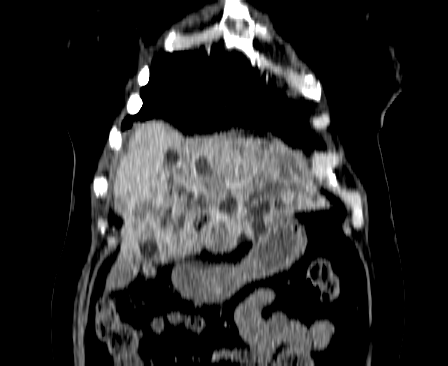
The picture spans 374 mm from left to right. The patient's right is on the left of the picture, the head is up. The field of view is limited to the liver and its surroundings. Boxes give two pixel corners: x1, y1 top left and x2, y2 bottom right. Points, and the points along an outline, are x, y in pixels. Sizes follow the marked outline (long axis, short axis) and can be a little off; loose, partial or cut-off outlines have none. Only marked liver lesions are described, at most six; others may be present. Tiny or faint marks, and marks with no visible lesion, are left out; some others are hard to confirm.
Liver CT with intravenous contrast, portal venous phase, coronal reformatted image, liver window.
FINDINGS: There are at least six marked areas on this plane; they are parts of at least two liver lesions. (1a) Large hypoattenuating part, in the left hepatic lobe, at (277, 171). (1b) Large hypoattenuating part, mostly in the left hepatic lobe, at (177, 204). (1c) Hypoattenuating part, in the left liver lobe, at (215, 237). (1d) 21 x 16 mm oval hypoattenuating part in the liver, outline 145,237 153,237 157,246 157,254 155,255 155,257 151,257 150,260 145,260 145,258 142,257 140,251 140,243 142,242 142,240 145,239. (2) Hypoattenuating focal lesion, 20 x 15 mm, in the left liver lobe, outline 227,192 230,192 230,194 233,195 236,201 236,209 235,212 232,213 232,215 226,215 225,212 221,212 221,210 219,209 220,201 223,200. (1e) Hypoattenuating part in the left hepatic lobe, subcapsular, at (243, 236).
Conclusion: Multiple liver lesions. All are hypoattenuating to the liver.